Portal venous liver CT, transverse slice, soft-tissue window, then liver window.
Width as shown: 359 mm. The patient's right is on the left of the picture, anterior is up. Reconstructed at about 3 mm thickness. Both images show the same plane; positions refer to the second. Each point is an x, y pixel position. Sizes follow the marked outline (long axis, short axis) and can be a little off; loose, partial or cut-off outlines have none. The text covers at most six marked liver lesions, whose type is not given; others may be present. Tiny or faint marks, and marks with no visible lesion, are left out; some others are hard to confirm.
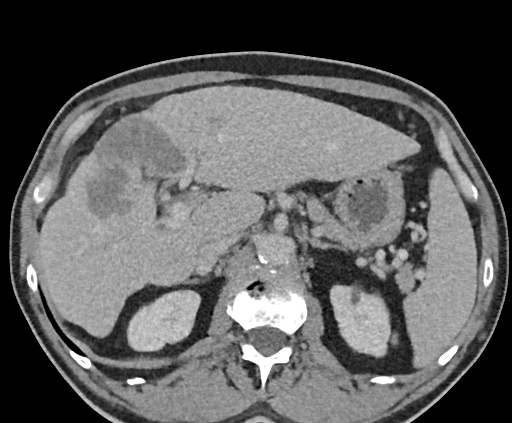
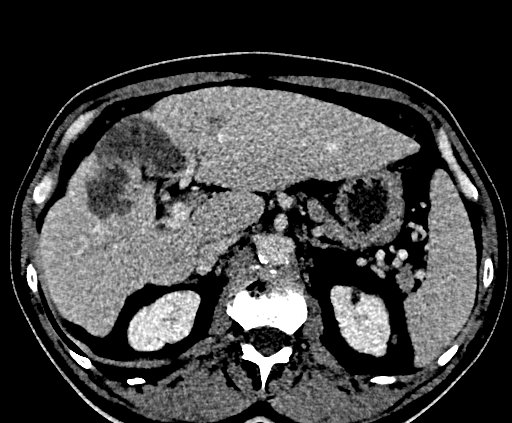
Findings: One marked liver lesion appears as two separate parts on this slice. (1a) Hypoattenuating, poorly enhancing part, 7.6 x 4.8 cm overall, mainly in the right lobe, at (136, 142). (1b) Rounded hypoattenuating part, 1.0 x 0.9 cm, in the left liver lobe, at (215, 122). Part 1a is hypoattenuating to the liver parenchyma by about 50 HU (45 versus 95 HU). Its outline is notched, as when neighboring lesions touch.